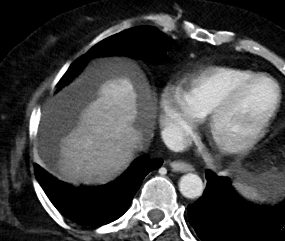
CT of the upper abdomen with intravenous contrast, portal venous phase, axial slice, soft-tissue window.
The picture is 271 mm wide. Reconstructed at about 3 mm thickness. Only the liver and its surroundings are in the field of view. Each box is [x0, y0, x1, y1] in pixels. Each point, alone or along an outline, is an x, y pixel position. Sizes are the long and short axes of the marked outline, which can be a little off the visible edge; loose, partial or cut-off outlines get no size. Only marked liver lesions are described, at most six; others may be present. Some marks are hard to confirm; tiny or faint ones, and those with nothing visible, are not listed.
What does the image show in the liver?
There is a hyperattenuating lesion in the liver. It is larger on the slices below.
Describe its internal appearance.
It is hyperattenuating to the liver parenchyma by about 35 HU (105 versus 70 HU).
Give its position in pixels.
Position: (111, 87).